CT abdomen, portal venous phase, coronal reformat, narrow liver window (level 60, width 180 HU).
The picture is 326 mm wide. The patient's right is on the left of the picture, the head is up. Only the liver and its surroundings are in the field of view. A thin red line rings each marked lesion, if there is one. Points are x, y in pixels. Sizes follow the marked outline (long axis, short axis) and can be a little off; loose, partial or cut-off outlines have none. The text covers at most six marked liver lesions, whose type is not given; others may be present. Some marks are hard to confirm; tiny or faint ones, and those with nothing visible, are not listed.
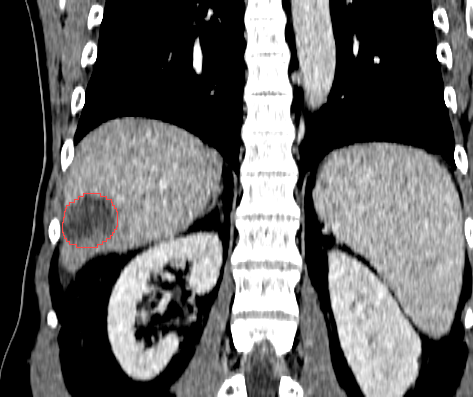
{"findings": "A hypoattenuating mass is seen in the right hepatic lobe; it measures about 40 by 35 mm on this plane.", "appearance": "It is hypoattenuating to the liver parenchyma by about 45 HU (30 versus 75 HU).", "impression": "Hypoattenuating mass in the right hepatic lobe, 4.0 cm on this plane."}